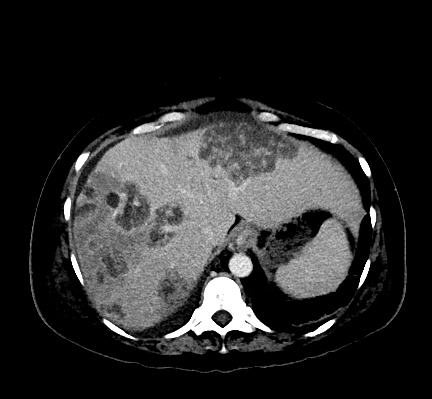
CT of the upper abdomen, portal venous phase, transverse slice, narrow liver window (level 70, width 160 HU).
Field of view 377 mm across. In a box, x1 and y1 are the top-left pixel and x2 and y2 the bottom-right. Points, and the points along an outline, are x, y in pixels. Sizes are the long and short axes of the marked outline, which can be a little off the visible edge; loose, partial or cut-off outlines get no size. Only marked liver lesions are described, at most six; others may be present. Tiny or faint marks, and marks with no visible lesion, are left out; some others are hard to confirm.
Description: This slice shows at least five marked areas, which belong to at least two liver lesions. (1a) Large poorly enhancing, hypoattenuating part, in the left hepatic lobe, subcapsular, at (242, 145). (1b) Large hypoattenuating part mostly in the right hepatic lobe, at (104, 193). (2) 32 x 27 mm hypoattenuating mass mainly in the right lobe, within x1=157 y1=271 x2=188 y2=306. (1c) 35 x 25 mm hypoattenuating part in the right hepatic lobe, posteriorly, within x1=92 y1=249 x2=127 y2=283. (1d) Hypoattenuating part in the right lobe, posteriorly, at (116, 309). Part 1a measures about 45 HU against about 90 HU in the liver around it.
Conclusion: Multiple liver lesions in both lobes. All are hypoattenuating to the liver.